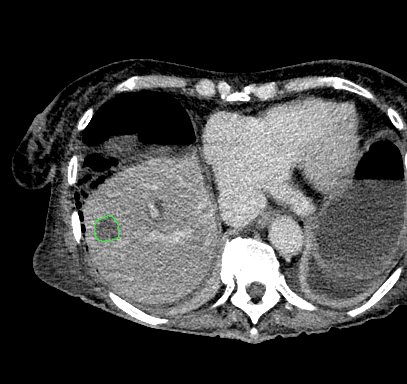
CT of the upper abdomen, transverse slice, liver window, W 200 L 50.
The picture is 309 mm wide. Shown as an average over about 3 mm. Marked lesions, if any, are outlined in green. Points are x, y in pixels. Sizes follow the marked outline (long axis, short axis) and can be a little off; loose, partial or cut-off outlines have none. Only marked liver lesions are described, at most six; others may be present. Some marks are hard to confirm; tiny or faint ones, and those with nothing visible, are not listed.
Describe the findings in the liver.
This slice shows a round hypoattenuating lesion in the right lobe, about 19 x 19 mm.
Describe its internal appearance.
It is hypoattenuating to the liver parenchyma by about 40 HU (30 versus 70 HU).